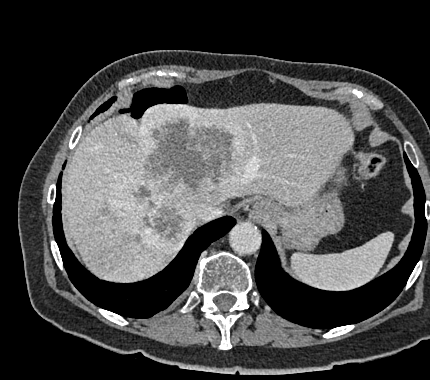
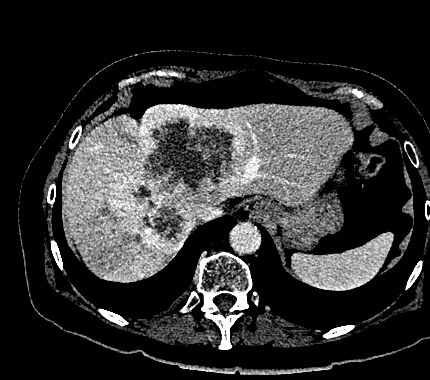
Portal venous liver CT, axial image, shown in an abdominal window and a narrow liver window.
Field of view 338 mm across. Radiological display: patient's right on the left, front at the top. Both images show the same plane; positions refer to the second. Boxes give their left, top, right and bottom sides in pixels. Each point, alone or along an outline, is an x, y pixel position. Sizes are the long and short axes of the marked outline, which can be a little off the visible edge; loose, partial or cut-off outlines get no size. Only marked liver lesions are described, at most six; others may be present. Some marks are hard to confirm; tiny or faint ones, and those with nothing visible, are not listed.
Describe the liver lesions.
Hypoattenuating mass lesion in the liver, subcapsular, about 112 x 85 mm.
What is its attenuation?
It is hypoattenuating to the liver parenchyma by about 35 HU (80 versus 115 HU). It is partially enhancing, ranging from about 25 to 145 HU.
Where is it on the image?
Location on the image: left=121, top=106, right=239, bottom=247.